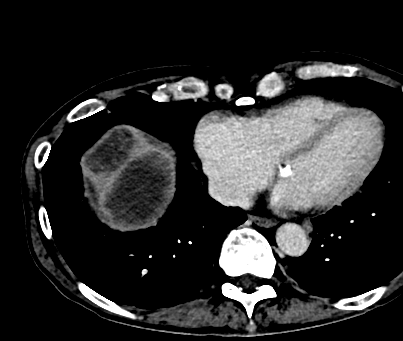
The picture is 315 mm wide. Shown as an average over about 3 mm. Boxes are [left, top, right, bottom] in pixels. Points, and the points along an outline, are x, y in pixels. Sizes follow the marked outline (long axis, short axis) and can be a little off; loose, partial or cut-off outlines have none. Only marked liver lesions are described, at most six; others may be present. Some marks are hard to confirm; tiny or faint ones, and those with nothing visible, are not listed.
CT of the upper abdomen, portal venous phase, transverse slice, narrow liver window (level 80, width 150 HU).
FINDINGS: Large lobulated hypoattenuating lesion mainly in the right lobe, abutting the liver capsule. This slice passes near its upper end. Its attenuation is about 30 HU; the adjacent liver is about 95 HU. Its outline is notched, as when neighboring lesions touch. Position: (142, 188).
Conclusion: Large lobulated hypoattenuating lesion mainly in the right lobe.